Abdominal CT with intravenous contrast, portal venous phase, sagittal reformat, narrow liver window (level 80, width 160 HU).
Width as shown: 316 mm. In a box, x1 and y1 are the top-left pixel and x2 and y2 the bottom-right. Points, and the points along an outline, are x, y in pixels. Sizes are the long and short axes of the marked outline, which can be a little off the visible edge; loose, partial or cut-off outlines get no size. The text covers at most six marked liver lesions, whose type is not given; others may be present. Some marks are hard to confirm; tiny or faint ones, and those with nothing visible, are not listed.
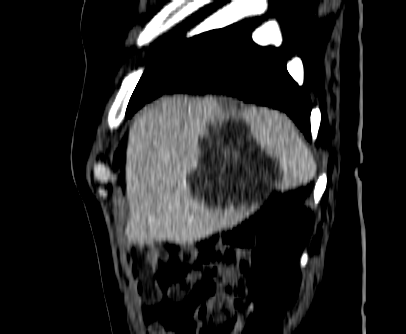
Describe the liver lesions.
Hypoattenuating mass in the right hepatic lobe, about 76 by 66 mm.
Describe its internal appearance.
Its attenuation is about 25 HU; the adjacent liver is about 90 HU.
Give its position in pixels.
Its edge follows 226,116 236,116 247,122 254,141 278,161 281,179 261,205 239,208 238,211 232,208 228,211 212,211 200,198 194,198 187,177 198,166 199,142 206,134 209,122 218,122.